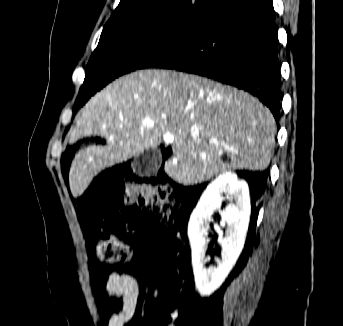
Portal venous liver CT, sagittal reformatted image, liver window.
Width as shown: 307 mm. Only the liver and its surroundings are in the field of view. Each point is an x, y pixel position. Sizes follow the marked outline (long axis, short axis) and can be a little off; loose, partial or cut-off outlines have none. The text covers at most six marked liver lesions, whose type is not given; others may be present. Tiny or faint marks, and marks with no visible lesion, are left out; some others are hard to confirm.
Round hypoattenuating lesion in the right hepatic lobe, about 11 by 9 mm. Its attenuation is about 10 HU; the adjacent liver is about 80 HU. It is well defined. Position: (225, 158).